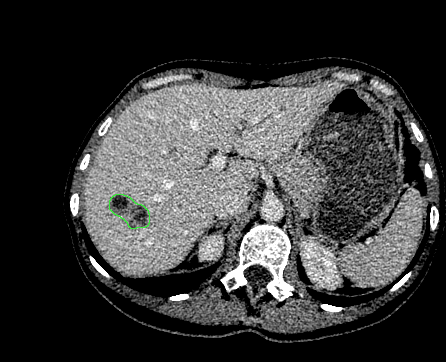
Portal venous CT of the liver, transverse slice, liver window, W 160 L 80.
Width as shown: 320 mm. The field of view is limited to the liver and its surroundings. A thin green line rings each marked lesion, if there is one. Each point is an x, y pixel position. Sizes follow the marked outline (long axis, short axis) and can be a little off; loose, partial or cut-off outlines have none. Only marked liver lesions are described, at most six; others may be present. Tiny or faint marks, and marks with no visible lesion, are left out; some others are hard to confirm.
- Findings: An ovoid hypoattenuating lesion is seen in the right lobe; it measures about 32 x 17 mm on this slice.
- Appearance: It measures about 50 HU against about 100 HU in the liver around it. It is partially enhancing, ranging from about 15 to 80 HU.
- Impression: Ovoid hypoattenuating lesion in the right lobe, up to 3.2 cm here.